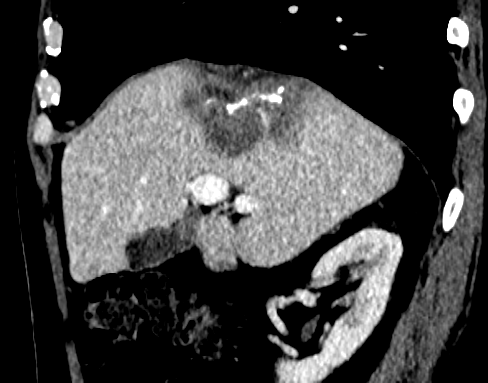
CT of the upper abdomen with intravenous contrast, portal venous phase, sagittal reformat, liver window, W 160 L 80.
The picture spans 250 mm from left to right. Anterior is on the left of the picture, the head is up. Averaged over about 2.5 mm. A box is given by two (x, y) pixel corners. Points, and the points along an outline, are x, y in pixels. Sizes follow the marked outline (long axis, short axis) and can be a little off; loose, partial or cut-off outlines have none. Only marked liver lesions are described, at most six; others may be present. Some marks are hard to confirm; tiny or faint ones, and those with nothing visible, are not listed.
{"findings": "There is a hypoattenuating mass in the liver, measuring about 68 by 48 mm.", "appearance": "It is hypoattenuating to the liver parenchyma by about 45 HU (60 versus 105 HU). Its attenuation is heterogeneous, from about 30 to 120 HU.", "position": "(182, 64)-(312, 157).", "impression": "Hypoattenuating mass in the liver, 6.8 cm on this plane."}